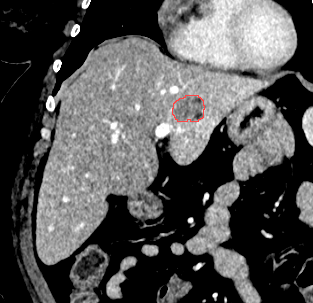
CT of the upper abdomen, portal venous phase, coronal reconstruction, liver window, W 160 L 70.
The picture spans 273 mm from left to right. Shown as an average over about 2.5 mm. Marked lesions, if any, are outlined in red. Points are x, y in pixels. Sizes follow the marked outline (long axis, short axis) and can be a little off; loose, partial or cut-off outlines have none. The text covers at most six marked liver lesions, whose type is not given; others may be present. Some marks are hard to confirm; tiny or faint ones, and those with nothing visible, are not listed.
On this image: A rounded hypoattenuating lesion is seen in the left liver lobe; it measures about 28 by 23 mm on this plane. Its attenuation is about 70 HU; the adjacent liver is about 100 HU.
IMPRESSION: Rounded hypoattenuating lesion in the left liver lobe, up to 2.8 cm here.